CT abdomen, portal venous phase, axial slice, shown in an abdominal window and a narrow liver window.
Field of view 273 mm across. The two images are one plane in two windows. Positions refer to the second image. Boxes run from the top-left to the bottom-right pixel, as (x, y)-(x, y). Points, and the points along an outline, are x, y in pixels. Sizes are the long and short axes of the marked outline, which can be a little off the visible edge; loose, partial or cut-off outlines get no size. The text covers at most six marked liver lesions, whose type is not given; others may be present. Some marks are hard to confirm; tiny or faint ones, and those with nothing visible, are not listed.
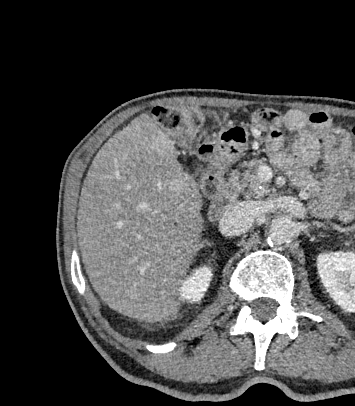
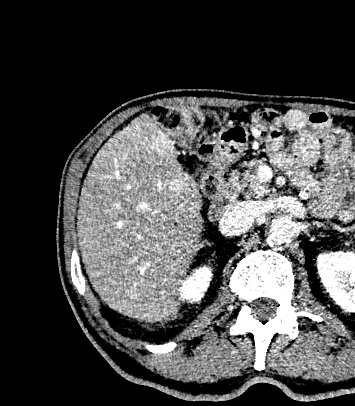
{"findings": "A hyperattenuating focal lesion is seen in the liver.", "appearance": "Its attenuation is about 105 HU; the adjacent liver is about 75 HU.", "position": "(161, 143).", "impression": "Hyperattenuating focal lesion in the liver."}